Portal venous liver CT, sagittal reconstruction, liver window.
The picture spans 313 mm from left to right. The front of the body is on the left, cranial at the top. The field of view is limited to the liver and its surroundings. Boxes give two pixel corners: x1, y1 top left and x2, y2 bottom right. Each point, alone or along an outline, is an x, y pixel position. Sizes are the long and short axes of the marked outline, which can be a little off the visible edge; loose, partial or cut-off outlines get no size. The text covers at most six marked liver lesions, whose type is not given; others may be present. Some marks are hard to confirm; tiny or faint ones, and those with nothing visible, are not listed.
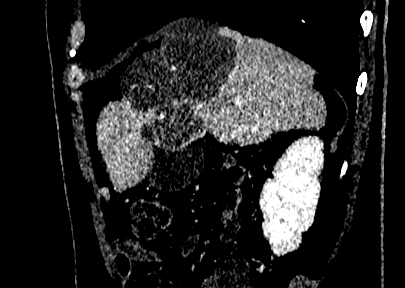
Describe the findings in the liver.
This plane shows a lobulated hypoattenuating, poorly enhancing lesion in the right lobe, abutting the liver capsule, about 102 by 69 mm overall.
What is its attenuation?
It measures about 40 HU against about 95 HU in the liver around it. It could be a cluster of lesions or two adjacent lesions that have merged.
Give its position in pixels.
Its outline runs through 184,19 213,23 221,35 234,40 235,57 233,68 215,95 192,105 193,114 201,119 202,130 181,145 168,146 158,139 157,129 169,117 171,110 134,108 123,90 123,78 137,58 161,49 167,28.